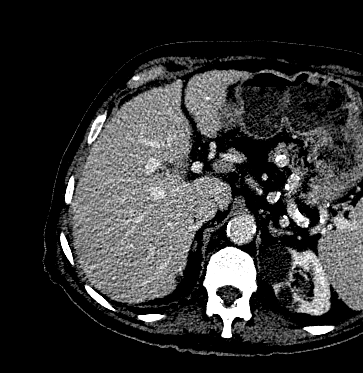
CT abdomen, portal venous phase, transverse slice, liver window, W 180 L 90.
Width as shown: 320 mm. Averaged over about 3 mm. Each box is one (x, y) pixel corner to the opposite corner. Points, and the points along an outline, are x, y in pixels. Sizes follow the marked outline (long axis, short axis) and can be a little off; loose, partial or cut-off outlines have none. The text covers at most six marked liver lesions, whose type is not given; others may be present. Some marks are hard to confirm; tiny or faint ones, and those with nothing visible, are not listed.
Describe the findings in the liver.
There is a hypoattenuating lesion in the right lobe, toward the back, measuring about 0.3 cm. It is too small to characterize.
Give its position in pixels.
Position: (176, 276) to (178, 279).